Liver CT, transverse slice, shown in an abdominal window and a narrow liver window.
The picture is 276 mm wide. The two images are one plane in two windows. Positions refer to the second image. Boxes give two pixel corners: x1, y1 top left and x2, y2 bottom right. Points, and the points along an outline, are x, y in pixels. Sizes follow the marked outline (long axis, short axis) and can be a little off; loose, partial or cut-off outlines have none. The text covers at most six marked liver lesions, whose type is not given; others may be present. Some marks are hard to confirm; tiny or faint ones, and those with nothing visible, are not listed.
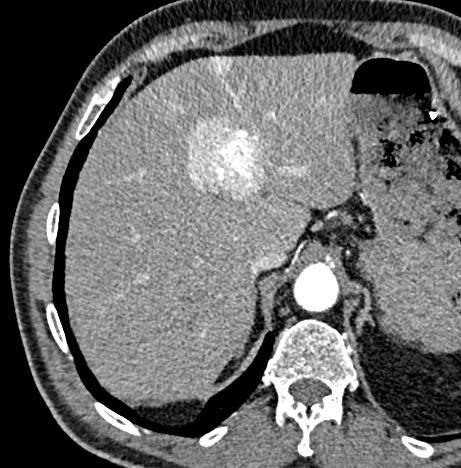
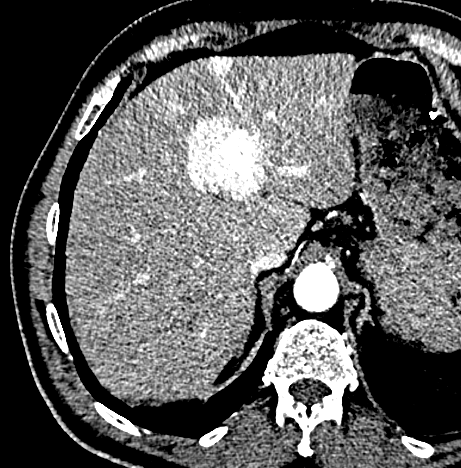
- Findings: This slice shows two marked liver lesions. (1) Hyperattenuating mass in the liver, at (219, 160). This slice passes near its lower end. (2) 13 x 11 mm hyperattenuating focal lesion in the left hepatic lobe, abutting the liver capsule, outline 212,58 225,58 230,63 229,69 222,74 214,74 210,70 210,60.
- Appearance: Lesion 1 measures about 180 HU against about 95 HU in the liver around it. It is heterogeneous.
- Impression: Two liver lesions on this slice.